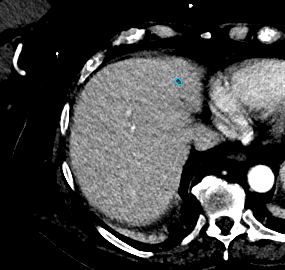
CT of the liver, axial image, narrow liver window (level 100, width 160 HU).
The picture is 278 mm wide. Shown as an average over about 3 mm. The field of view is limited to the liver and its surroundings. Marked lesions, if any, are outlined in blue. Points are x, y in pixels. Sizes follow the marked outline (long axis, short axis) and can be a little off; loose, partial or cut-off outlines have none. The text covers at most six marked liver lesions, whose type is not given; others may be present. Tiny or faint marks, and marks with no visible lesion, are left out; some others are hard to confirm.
Findings: There is a hypoattenuating lesion in the liver, measuring about 0.6 x 0.4 cm. It is too small to characterize.
Summary: Hypoattenuating lesion in the liver, 6 mm on this slice.